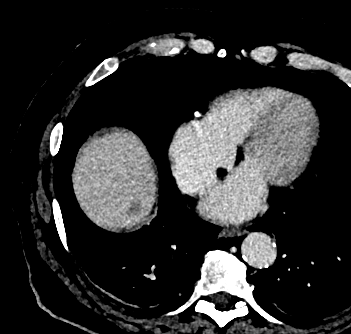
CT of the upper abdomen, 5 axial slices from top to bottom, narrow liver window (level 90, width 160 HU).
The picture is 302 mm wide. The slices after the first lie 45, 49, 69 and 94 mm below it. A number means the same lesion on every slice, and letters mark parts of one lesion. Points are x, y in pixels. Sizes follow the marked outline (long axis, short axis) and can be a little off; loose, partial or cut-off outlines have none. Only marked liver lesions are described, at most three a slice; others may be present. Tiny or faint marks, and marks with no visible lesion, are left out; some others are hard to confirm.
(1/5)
(1) There is a hypoattenuating lesion in the right hepatic lobe, measuring about 14 by 11 mm. It is hypoattenuating to the liver parenchyma by about 25 HU (80 versus 105 HU). Position: (134, 209).
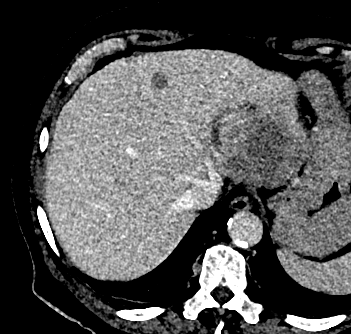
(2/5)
This slice shows at least three marked liver lesions. (2) Large hypoattenuating lesion in the left lobe, at (251, 142). (3) 15 by 14 mm rounded hypoattenuating lesion in the left hepatic lobe, at (159, 80). (4) Hypoattenuating lesion, in the left hepatic lobe, at (240, 82). It is larger on the slices above. Lesion 2 measures about 75 HU against about 100 HU in the liver around it.
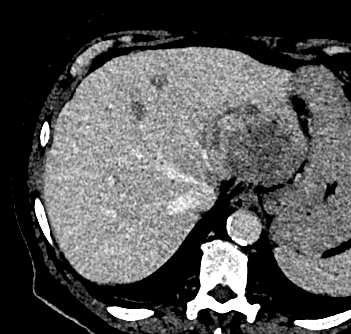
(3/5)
This slice shows at least three marked liver lesions. (2) Large hypoattenuating lesion, in the left liver lobe, at (251, 143). (5) Hypoattenuating focal lesion, 17 by 13 mm, in the liver, at (137, 109). (3) 14 by 12 mm round hypoattenuating lesion in the left hepatic lobe, at (158, 81). Lesion 2 is hypoattenuating to the liver parenchyma by about 30 HU (70 versus 100 HU).
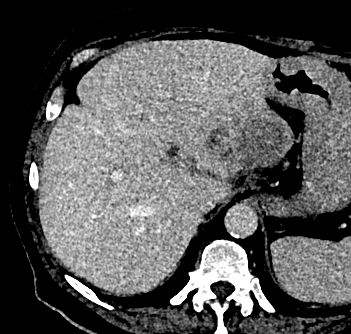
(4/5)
This slice shows two marked liver lesions. (2) Large hypoattenuating lesion, in the left hepatic lobe, subcapsular, at (247, 141). (6) Hypoattenuating lesion, in the liver, at (174, 157). Lesion 2 measures about 75 HU against about 100 HU in the liver around it.
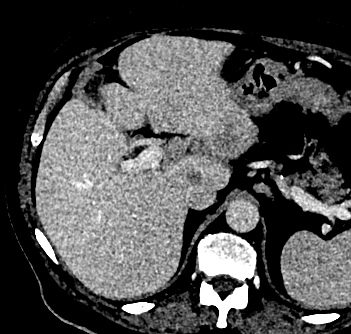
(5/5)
Two marked liver lesions are seen on this slice. (2) Faintly hypoattenuating focal lesion in the left lobe, at (231, 142). It is larger on the slices above. (7) Hypoattenuating lesion, 13 by 12 mm, in the liver, at (193, 176). Lesion 2 measures about 85 HU against about 95 HU in the liver around it.
Impression: Seven marked liver lesions are seen on these slices in both lobes.